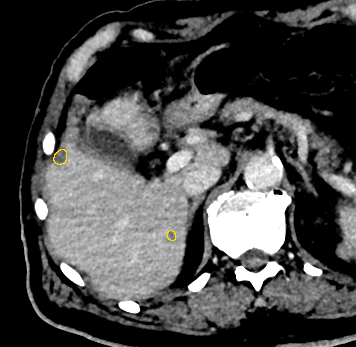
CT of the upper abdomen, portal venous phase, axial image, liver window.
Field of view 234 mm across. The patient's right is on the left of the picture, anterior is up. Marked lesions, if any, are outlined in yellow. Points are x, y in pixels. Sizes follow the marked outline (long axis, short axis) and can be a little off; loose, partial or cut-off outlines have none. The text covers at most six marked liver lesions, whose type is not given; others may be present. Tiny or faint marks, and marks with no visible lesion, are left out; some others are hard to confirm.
Findings: Two marked liver lesions are seen on this slice. (1) Poorly enhancing, hypoattenuating lesion, 1.0 x 0.8 cm, in the right lobe, at (60, 157). (2) Hypoattenuating lesion, 0.6 cm, in the right lobe, posteriorly, at (171, 235). At this size, lesion 2 is too small to characterize. Lesion 1's attenuation is about 55 HU; the adjacent liver is about 100 HU.
IMPRESSION: Two liver lesions in the right lobe, the largest 1.0 cm on this slice.